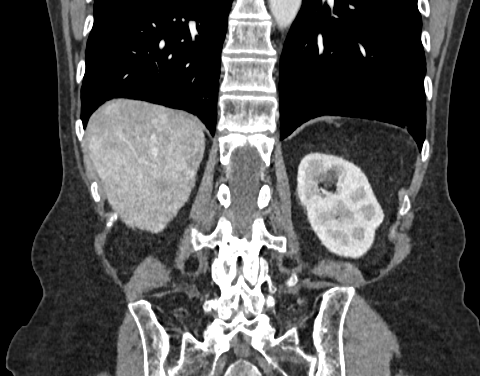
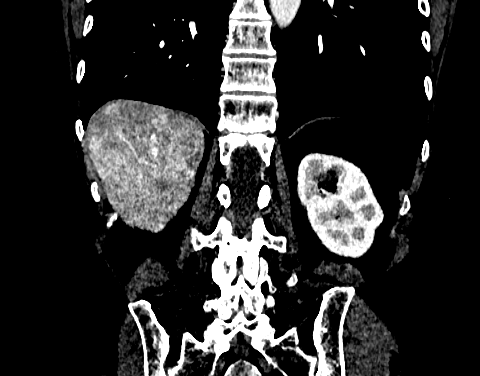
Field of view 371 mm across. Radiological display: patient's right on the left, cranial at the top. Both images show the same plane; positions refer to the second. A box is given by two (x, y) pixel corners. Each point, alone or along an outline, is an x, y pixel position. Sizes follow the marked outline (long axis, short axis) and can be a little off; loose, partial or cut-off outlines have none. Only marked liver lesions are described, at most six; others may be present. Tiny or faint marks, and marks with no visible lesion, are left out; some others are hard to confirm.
Liver CT, portal venous phase, coronal reconstruction, soft-tissue window, then liver window.
- Findings: This plane shows at least two marked areas that join into one lesion outside it. (1a) Slightly hypoattenuating part, in the right lobe, subcapsular, at (173, 190). (1b) Hypoattenuating part in the liver, at (193, 157).
- Appearance: Part 1a measures about 100 HU against about 115 HU in the liver around it.